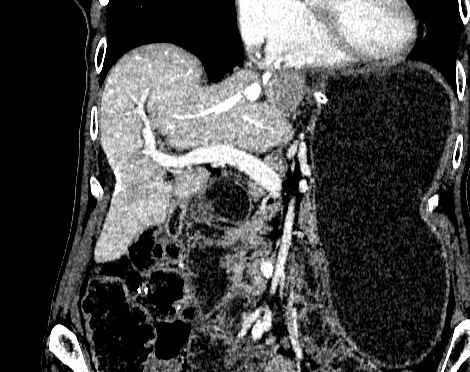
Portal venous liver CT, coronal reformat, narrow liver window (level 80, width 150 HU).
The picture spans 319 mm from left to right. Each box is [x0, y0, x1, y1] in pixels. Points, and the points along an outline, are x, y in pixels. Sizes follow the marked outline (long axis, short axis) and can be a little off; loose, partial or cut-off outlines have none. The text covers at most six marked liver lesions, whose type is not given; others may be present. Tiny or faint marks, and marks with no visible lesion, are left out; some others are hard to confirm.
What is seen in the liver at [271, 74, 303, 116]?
Oval hypoattenuating mass in the liver, about 3.0 x 2.2 cm. It is hypoattenuating to the liver parenchyma by about 20 HU (85 versus 105 HU).
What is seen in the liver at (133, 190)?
Hypoattenuating lesion in the right lobe. This plane passes near its edge. It is hypoattenuating to the liver parenchyma by about 20 HU (95 versus 115 HU).